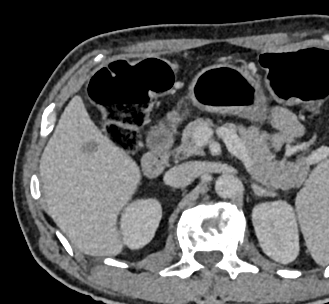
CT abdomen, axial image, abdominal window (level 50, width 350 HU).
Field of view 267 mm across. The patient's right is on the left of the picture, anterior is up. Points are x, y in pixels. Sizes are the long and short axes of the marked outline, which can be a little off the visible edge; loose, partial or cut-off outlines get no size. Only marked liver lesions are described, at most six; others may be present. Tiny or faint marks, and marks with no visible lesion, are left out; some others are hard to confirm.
{"findings": "There is a hypoattenuating focal lesion in the right hepatic lobe, measuring about 1.5 x 1.1 cm.", "appearance": "Its attenuation is about 45 HU; the adjacent liver is about 95 HU.", "impression": "Hypoattenuating focal lesion, 1.5 cm, in the right hepatic lobe."}